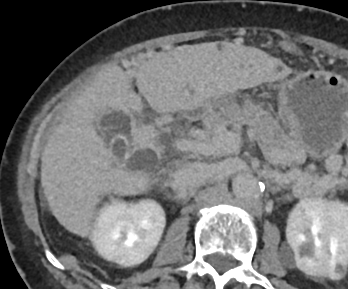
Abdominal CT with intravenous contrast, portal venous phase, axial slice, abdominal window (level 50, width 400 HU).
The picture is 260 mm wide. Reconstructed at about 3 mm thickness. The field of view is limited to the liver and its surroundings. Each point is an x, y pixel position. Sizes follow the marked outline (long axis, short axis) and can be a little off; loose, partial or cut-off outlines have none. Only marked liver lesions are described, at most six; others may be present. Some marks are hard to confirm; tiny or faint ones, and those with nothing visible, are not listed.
Description: This slice shows two marked liver lesions. (1) Hypoattenuating lesion, in the left lobe, at (220, 48). (2) Hypoattenuating lesion, 6 mm, in the left hepatic lobe, at (279, 68). At this size, lesion 2 is too small to characterize.
Impression: Multiple liver lesions in the left lobe.